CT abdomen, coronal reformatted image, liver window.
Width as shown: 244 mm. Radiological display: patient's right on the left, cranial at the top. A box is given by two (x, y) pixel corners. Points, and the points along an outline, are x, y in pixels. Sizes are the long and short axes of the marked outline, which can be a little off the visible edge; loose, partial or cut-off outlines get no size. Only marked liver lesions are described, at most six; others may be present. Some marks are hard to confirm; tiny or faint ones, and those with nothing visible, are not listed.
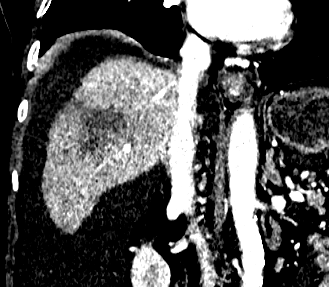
{"findings": "This plane shows a lobulated hypoattenuating mass lesion in the right hepatic lobe, about 4.4 x 4.0 cm overall.", "appearance": "It is hypoattenuating to the liver parenchyma by about 45 HU (75 versus 120 HU). Its outline is notched, as when neighboring lesions touch.", "position": "Its bounding box is (71, 98)-(125, 154).", "impression": "Lobulated hypoattenuating mass lesion in the right hepatic lobe, 4.4 cm on this plane."}